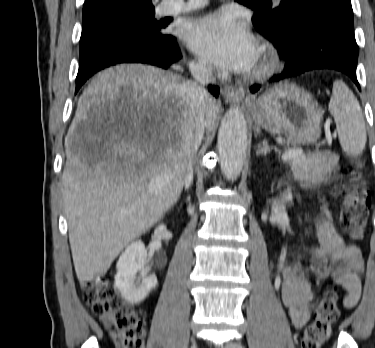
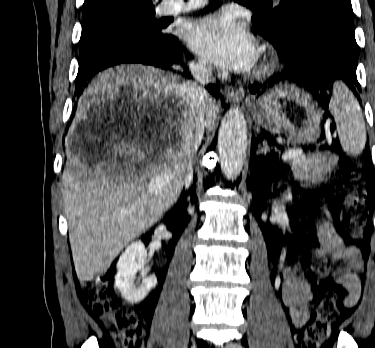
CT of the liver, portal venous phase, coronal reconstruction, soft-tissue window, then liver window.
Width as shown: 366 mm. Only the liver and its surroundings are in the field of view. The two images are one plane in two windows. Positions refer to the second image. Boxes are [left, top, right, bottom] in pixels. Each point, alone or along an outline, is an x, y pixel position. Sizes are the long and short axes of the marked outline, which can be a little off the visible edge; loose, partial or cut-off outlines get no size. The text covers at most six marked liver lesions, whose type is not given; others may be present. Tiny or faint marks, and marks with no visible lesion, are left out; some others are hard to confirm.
Hypoattenuating, poorly enhancing lesion in the right liver lobe, about 124 x 91 mm. Its attenuation is about 40 HU; the adjacent liver is about 85 HU. Location on the image: [68, 84, 189, 183].